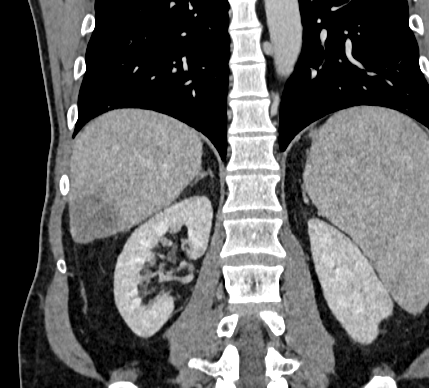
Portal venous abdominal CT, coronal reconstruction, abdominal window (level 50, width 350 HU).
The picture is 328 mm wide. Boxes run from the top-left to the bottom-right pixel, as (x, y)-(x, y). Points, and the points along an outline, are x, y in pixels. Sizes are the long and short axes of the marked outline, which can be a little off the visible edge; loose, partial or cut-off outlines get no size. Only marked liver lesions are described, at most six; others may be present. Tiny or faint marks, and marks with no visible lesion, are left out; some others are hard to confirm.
Poorly enhancing, hypoattenuating mass lesion in the right liver lobe, subcapsular, about 45 x 41 mm. Its attenuation is about 50 HU; the adjacent liver is about 85 HU. Outline: (96, 187) (105, 188) (116, 200) (119, 208) (120, 219) (118, 228) (110, 231) (109, 233) (96, 235) (95, 237) (88, 239) (76, 238) (71, 225) (72, 200) (82, 189) (93, 189).